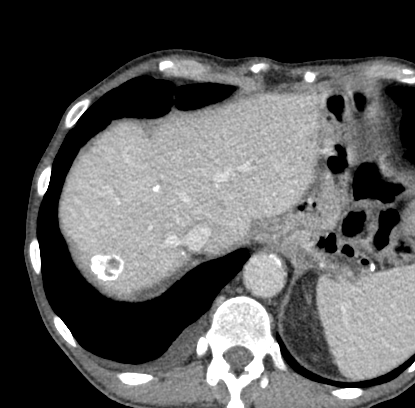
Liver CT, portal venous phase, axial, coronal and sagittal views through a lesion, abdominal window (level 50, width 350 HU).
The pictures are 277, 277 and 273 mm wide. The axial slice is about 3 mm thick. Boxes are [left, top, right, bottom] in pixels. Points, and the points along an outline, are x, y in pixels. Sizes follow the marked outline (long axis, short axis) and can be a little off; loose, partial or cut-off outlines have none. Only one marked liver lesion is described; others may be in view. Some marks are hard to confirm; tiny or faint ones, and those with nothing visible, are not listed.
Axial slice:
A hyperattenuating lesion is seen in the right liver lobe, posteriorly; it measures about 21 x 17 mm on this slice. Its attenuation is about 205 HU; the adjacent liver is about 120 HU. It contains markedly hyperattenuating material (over 300 HU) at (96, 267). It lies within [90, 256, 120, 280].
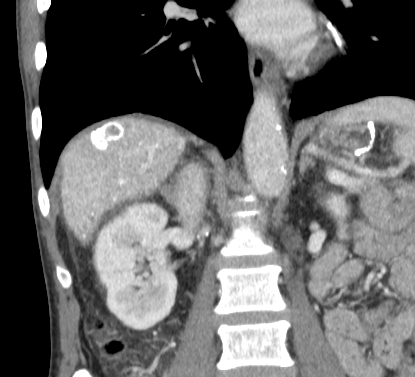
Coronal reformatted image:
22 x 16 mm. Position: [90, 123, 120, 149].
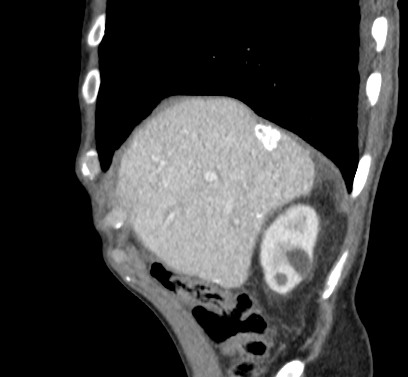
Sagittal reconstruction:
18 x 16 mm. Location on the image: [256, 124, 280, 149].
IMPRESSION: The lesion is 2.1 x 1.7 x 1.8 cm in extent (transverse x anteroposterior x craniocaudal), about 3.1 mL.